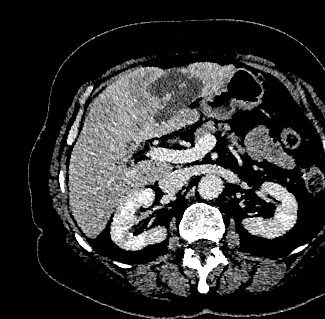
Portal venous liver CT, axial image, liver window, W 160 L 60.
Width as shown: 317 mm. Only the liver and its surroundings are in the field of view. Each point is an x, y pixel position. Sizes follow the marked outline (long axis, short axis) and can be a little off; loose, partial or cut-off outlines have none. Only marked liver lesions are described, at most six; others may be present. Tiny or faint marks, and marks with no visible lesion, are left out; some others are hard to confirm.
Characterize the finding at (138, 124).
Hypoattenuating lesion in the liver.
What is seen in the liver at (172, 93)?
Large hypoattenuating lesion mainly in the left lobe.